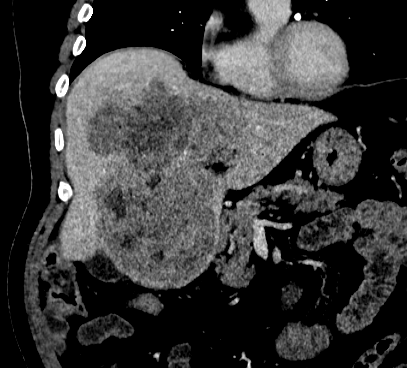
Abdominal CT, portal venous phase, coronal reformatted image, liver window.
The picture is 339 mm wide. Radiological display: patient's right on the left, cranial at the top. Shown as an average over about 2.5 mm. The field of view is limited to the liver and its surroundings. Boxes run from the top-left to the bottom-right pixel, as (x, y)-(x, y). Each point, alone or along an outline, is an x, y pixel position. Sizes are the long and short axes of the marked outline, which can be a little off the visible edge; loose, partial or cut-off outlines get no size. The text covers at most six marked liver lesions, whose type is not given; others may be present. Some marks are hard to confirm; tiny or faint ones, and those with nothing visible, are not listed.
On this image: There is a large lobulated hypoattenuating lesion mostly in the right hepatic lobe. It measures about 65 HU against about 100 HU in the liver around it. It enhances only in part, measuring from about 35 to 90 HU. Its outline is notched, as when neighboring lesions touch. Position: (157, 224).
Conclusion: Large lobulated hypoattenuating lesion mostly in the right hepatic lobe on this plane.